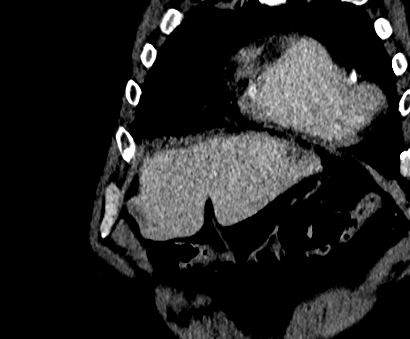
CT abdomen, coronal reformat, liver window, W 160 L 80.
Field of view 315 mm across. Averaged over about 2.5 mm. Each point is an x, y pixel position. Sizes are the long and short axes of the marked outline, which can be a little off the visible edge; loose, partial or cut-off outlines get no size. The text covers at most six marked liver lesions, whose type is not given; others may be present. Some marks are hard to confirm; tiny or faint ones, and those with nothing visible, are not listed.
{"findings": "Two marked liver lesions are seen on this plane. (1) Hypoattenuating lesion, 1.8 x 1.3 cm, in the left hepatic lobe, at (293, 153). (2) Hypoattenuating lesion, in the liver, subcapsular, at (136, 211). This plane passes near its edge.", "appearance": "Lesion 1 measures about 50 HU against about 85 HU in the liver around it.", "impression": "Two liver lesions, the largest 1.8 cm on this plane."}